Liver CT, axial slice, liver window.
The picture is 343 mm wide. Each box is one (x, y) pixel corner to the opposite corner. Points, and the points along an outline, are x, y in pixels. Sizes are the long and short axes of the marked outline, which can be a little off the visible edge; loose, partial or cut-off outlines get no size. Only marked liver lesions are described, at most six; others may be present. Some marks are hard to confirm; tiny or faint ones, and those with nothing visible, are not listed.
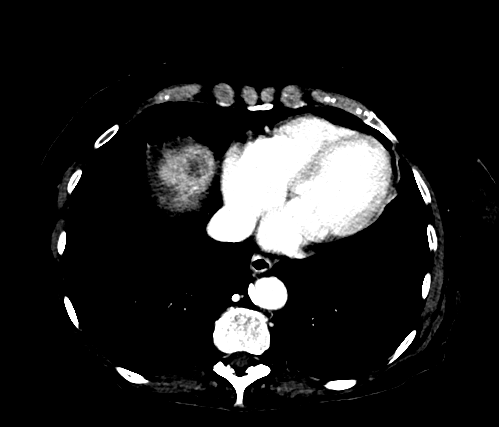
{"findings": "There is a rounded hypoattenuating lesion in the left hepatic lobe. This slice passes near its upper end.", "appearance": "It is hypoattenuating to the liver parenchyma by about 35 HU (90 versus 125 HU).", "position": "(196, 166).", "impression": "Rounded hypoattenuating lesion in the left hepatic lobe."}